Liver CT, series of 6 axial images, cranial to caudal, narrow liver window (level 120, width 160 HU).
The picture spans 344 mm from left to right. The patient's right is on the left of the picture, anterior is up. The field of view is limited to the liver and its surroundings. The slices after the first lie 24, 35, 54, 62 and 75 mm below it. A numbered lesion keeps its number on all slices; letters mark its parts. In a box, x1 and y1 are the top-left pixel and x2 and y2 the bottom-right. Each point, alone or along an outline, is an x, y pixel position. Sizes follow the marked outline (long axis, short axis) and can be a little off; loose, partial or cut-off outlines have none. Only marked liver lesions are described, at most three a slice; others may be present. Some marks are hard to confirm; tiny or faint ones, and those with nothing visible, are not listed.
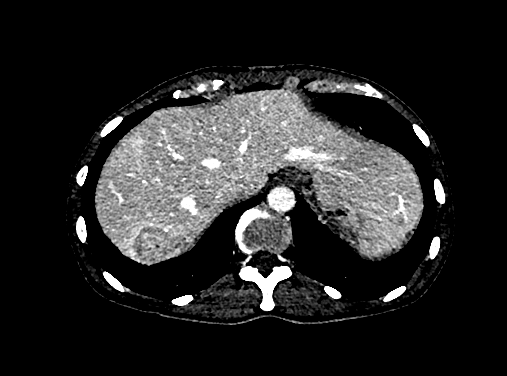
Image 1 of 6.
(1) An ovoid heterogeneous mass lesion is seen in the right lobe, posteriorly, abutting the liver capsule; it measures about 35 x 26 mm on this slice. Its bounding box is x1=136 y1=226 x2=184 y2=261.
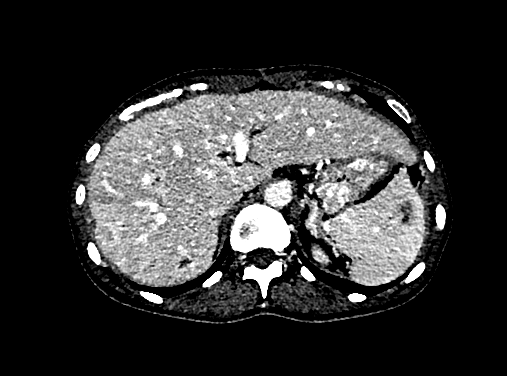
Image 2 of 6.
(2) This slice shows a hypoattenuating lesion in the right liver lobe, posteriorly, about 6 mm. At this size it is too small to characterize. Location on the image: x1=181 y1=259 x2=188 y2=266.
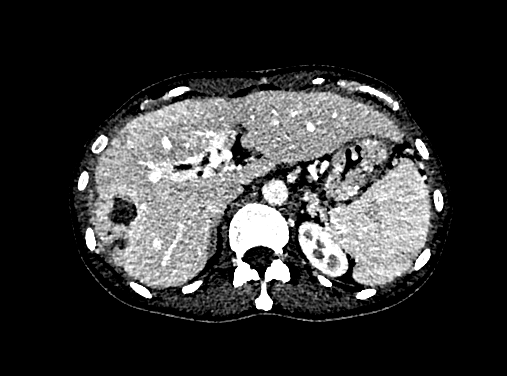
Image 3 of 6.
This slice shows two marked liver lesions. (3) 21 x 20 mm round hypoattenuating lesion in the right liver lobe, within x1=108 y1=198 x2=136 y2=225. (4) Hypoattenuating lesion, in the right liver lobe, toward the back, at (119, 243). Lesion 3's attenuation is about 60 HU; the adjacent liver is about 155 HU.
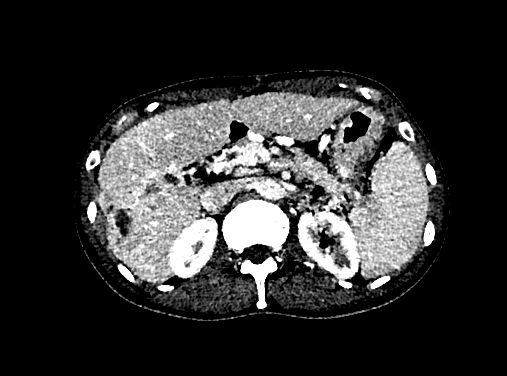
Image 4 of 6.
At least two marked liver lesions are seen on this slice. (3) Hypoattenuating lesion, in the right hepatic lobe, at (123, 221). (5) Hypoattenuating focal lesion, in the right hepatic lobe, at (151, 188). This slice passes near its upper end. Lesion 3's attenuation is about 80 HU; the adjacent liver is about 155 HU. Its margin is well defined.
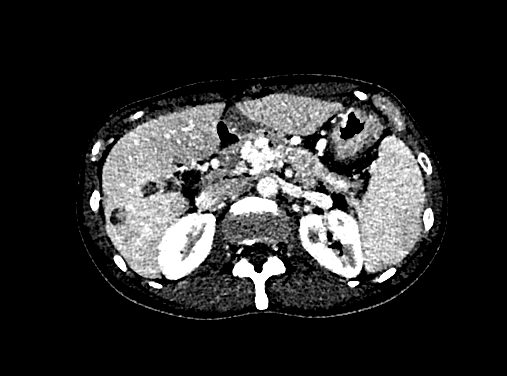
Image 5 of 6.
There are at least three marked areas on this slice; they are parts of at least two liver lesions. (5a) 13 x 10 mm hypoattenuating part in the right lobe, within x1=142 y1=181 x2=160 y2=196. (3) 12 x 10 mm round hypoattenuating lesion in the right hepatic lobe, within x1=109 y1=209 x2=124 y2=224. (5b) Hypoattenuating part, 9 mm, in the right lobe, within x1=162 y1=181 x2=175 y2=191. Part 5a is hypoattenuating to the liver parenchyma by about 80 HU (80 versus 160 HU). It is well defined.
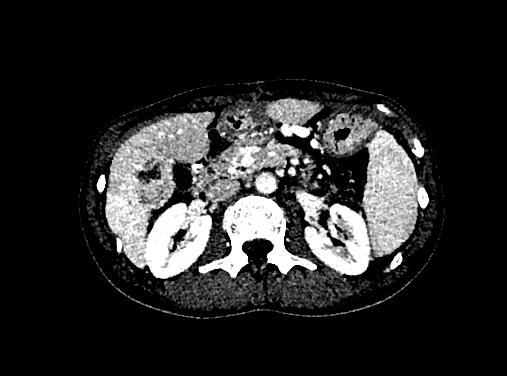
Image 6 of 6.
(5) This slice shows a hypoattenuating mass lesion in the right hepatic lobe, about 32 x 17 mm overall. Its attenuation is about 120 HU; the adjacent liver is about 155 HU. Its attenuation is heterogeneous, from about 45 to 160 HU. Position: x1=137 y1=159 x2=167 y2=204.
IMPRESSION: Five marked liver lesions are seen on these slices in the right lobe.